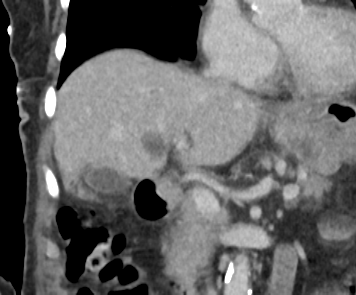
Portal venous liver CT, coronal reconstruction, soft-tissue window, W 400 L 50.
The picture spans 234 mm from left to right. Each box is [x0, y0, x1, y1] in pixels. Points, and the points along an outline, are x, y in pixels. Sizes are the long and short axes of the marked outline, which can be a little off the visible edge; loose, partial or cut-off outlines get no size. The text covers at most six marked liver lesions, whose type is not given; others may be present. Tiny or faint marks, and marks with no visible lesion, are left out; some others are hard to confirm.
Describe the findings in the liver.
This plane shows a hypoattenuating lesion in the right lobe, about 19 x 15 mm.
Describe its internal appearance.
It is hypoattenuating to the liver parenchyma by about 70 HU (30 versus 100 HU).
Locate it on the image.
Its bounding box is [142, 132, 168, 157].